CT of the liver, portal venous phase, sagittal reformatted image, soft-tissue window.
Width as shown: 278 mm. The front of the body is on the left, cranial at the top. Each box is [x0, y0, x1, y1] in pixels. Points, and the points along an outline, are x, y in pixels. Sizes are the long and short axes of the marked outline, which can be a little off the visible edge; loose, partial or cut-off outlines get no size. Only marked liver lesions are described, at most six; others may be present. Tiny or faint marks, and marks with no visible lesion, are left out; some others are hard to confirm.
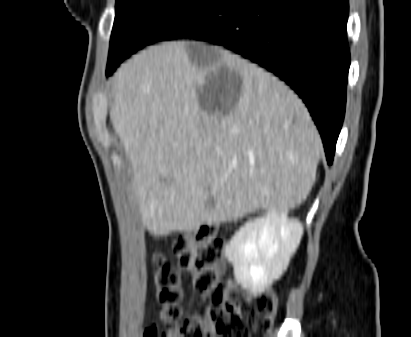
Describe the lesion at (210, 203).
Hypoattenuating focal lesion in the right lobe, about 10 x 7 mm. Its attenuation is about 60 HU; the adjacent liver is about 110 HU.
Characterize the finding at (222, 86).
Lobulated hypoattenuating mass in the right hepatic lobe, abutting the liver capsule, about 57 x 34 mm overall. Its attenuation is about 40 HU; the adjacent liver is about 110 HU. It could be a cluster of lesions or two adjacent lesions that have merged. Its margin is well defined.